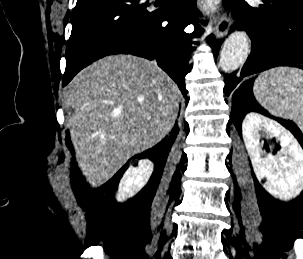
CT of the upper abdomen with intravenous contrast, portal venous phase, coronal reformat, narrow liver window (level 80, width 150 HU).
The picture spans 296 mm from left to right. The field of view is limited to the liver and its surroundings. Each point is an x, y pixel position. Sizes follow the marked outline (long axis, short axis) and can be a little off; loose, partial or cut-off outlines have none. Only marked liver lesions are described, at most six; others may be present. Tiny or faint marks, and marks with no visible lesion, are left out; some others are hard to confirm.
{"findings": "There is a hypoattenuating lesion in the right lobe, measuring about 0.9 x 0.7 cm. At this size it is too small to characterize.", "position": "It lies at (71, 111).", "impression": "Hypoattenuating lesion in the right lobe, 9 mm on this plane."}